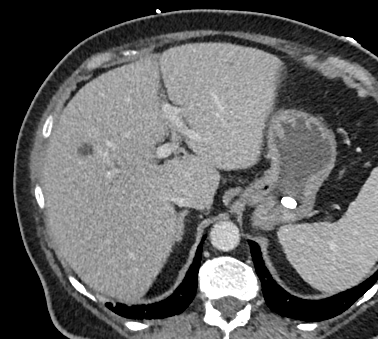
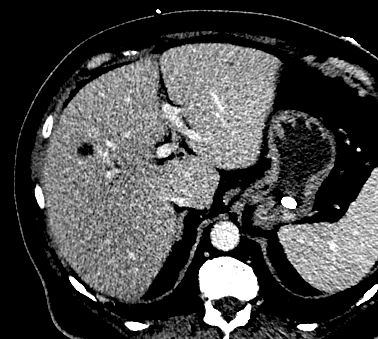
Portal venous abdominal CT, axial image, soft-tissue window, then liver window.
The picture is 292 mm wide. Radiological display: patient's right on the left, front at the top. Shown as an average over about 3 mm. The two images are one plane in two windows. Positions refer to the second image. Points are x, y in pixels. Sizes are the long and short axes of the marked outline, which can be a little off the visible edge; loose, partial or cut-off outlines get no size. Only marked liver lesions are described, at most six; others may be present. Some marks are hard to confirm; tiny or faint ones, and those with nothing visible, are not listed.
Findings: There is a hypoattenuating lesion in the right liver lobe. It is larger on the slices above. It measures about 0 HU against about 85 HU in the liver around it. It is well circumscribed. Position: (86, 149).
Conclusion: Hypoattenuating lesion in the right liver lobe on this slice.